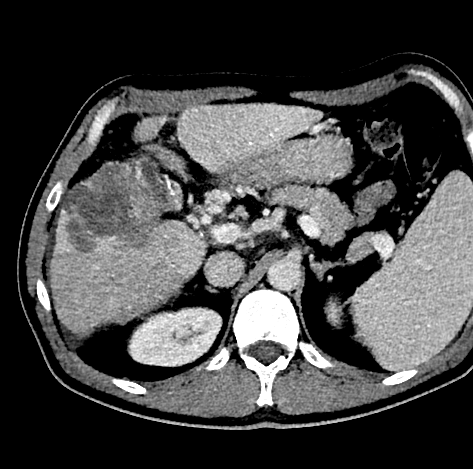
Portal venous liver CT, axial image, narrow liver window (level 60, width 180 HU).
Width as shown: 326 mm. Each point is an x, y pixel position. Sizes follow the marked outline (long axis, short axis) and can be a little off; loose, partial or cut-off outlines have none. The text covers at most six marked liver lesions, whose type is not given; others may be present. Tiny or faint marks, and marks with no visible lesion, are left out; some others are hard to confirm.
FINDINGS: A large poorly enhancing, hypoattenuating mass is seen in the right hepatic lobe, subcapsular. It measures about 45 HU against about 80 HU in the liver around it. It lies at (114, 203).
Impression: Large poorly enhancing, hypoattenuating mass in the right hepatic lobe.